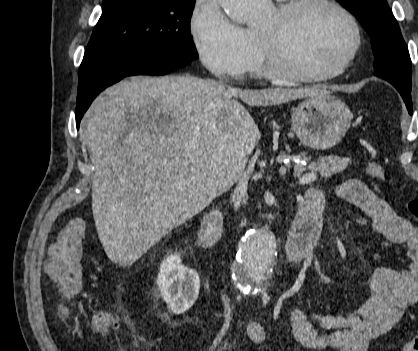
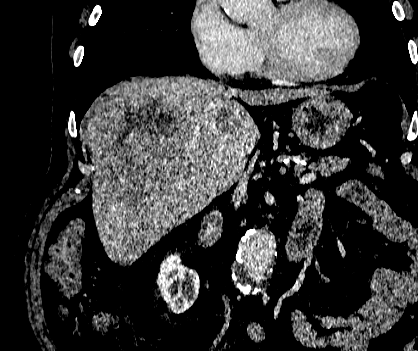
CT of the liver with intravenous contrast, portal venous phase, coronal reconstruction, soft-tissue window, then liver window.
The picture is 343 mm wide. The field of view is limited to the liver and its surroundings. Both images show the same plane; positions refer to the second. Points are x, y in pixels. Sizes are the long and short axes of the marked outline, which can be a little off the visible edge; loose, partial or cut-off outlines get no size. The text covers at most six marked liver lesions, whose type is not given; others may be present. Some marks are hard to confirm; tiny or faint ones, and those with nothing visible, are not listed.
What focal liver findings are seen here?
Two marked liver lesions are seen on this plane. (1) Large hypoattenuating lesion mainly in the right lobe, at (142, 139). (2) 22 by 19 mm round hypoattenuating lesion in the left lobe, at (226, 120).
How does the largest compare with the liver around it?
Lesion 1 measures about 65 HU against about 85 HU in the liver around it.